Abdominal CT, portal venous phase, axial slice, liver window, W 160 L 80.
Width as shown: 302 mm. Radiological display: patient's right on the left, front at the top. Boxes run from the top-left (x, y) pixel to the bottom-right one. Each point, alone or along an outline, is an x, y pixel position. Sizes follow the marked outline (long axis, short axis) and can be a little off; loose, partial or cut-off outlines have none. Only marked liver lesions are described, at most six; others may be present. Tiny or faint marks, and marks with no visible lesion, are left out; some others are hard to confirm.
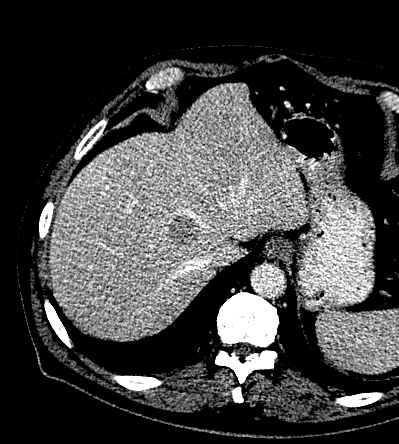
Findings: There is a hypoattenuating lesion in the liver, measuring about 23 x 22 mm. It measures about 75 HU against about 100 HU in the liver around it. Its edge follows 177,216 191,218 198,226 198,233 196,237 187,244 177,243 172,239 169,234 169,227 174,218.
Conclusion: Hypoattenuating lesion, 2.3 cm, in the liver.